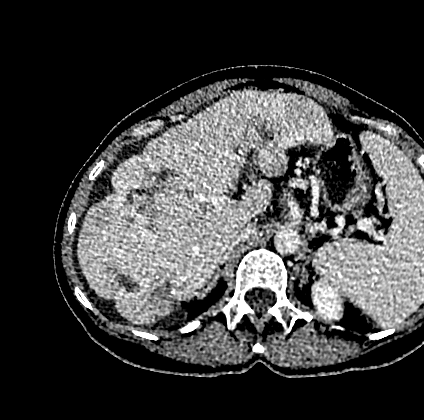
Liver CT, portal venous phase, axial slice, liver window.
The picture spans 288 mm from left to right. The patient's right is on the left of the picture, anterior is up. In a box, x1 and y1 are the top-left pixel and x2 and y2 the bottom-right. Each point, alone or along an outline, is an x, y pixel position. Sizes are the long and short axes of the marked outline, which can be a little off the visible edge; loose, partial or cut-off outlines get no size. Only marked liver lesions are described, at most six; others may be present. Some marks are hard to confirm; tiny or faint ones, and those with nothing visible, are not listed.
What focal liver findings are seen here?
At least four marked liver lesions are seen on this slice. (1) Hypoattenuating lesion in the right lobe, at (141, 200). (2) Hypoattenuating, poorly enhancing lesion, 21 by 11 mm, in the right lobe, within x1=113 y1=270 x2=138 y2=291. (3) Hypoattenuating focal lesion in the left lobe, at (252, 128). (4) Hypoattenuating focal lesion, 14 by 9 mm, in the right hepatic lobe, within x1=154 y1=283 x2=170 y2=299.
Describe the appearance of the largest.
Lesion 1 measures about 70 HU against about 100 HU in the liver around it. It enhances only in part, measuring from about 25 to 100 HU. Its outline is notched, as when neighboring lesions touch.